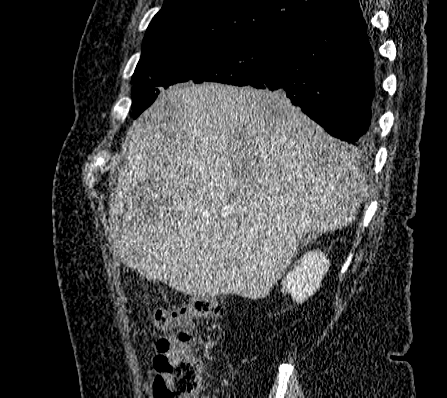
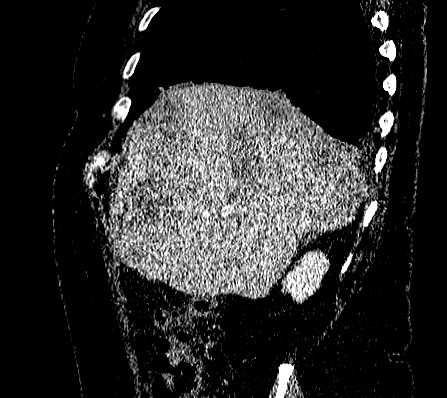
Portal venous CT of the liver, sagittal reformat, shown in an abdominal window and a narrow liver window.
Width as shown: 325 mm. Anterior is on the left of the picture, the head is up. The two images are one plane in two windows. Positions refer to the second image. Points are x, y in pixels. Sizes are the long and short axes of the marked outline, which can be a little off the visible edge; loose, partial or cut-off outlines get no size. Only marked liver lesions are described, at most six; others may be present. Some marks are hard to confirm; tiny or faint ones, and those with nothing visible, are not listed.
{"findings": "This plane shows at least five marked liver lesions. (1) Hypoattenuating mass lesion in the liver, at (155, 199). (2) Hypoattenuating lesion in the right liver lobe, at (242, 163). (3) Hypoattenuating lesion, in the liver, at (168, 126). (4) Hypoattenuating mass, in the right lobe, toward the back, at (317, 149). (5) Ovoid hypoattenuating lesion, 20 by 14 mm, in the right liver lobe, at (269, 112).", "appearance": "Lesion 1 measures about 65 HU against about 90 HU in the liver around it. It enhances only in part, measuring from about 15 to 115 HU.", "impression": "Multiple liver lesions. All are hypoattenuating to the liver."}